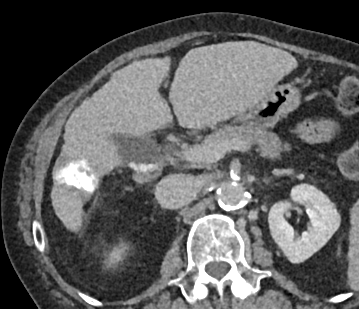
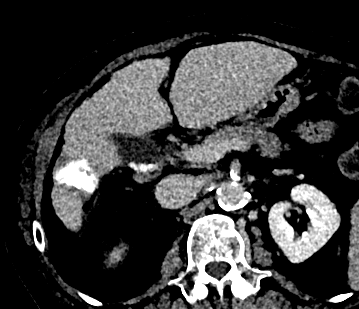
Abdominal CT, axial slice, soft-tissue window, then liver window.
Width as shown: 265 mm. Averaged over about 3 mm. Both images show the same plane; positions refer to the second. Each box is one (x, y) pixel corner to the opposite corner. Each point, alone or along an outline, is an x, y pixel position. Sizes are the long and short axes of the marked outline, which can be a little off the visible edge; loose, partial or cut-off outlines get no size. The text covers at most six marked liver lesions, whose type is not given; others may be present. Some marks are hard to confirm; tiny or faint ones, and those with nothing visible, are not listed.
There is an ovoid hyperattenuating mass in the right lobe, subcapsular, measuring about 34 x 25 mm. It measures about 235 HU against about 90 HU in the liver around it. Its attenuation is heterogeneous. It contains markedly hyperattenuating material (over 500 HU) at (85, 182). Its outline runs through 76,157 83,157 96,173 97,188 91,194 85,194 66,185 62,185 54,179 55,169.